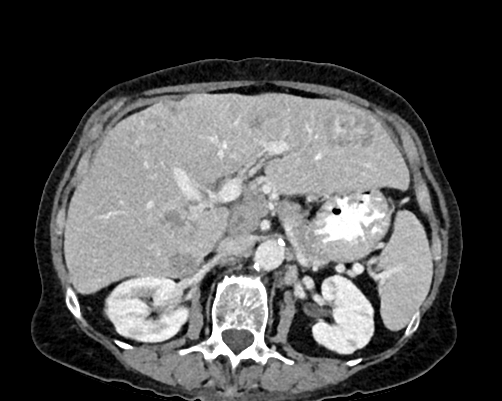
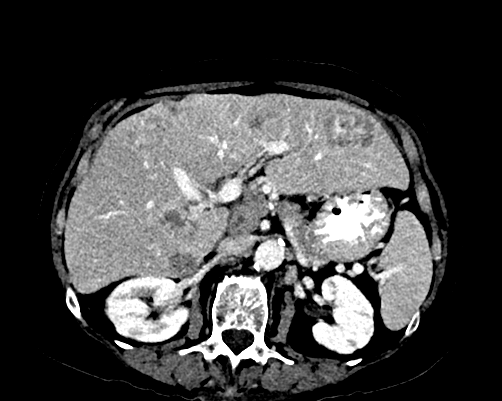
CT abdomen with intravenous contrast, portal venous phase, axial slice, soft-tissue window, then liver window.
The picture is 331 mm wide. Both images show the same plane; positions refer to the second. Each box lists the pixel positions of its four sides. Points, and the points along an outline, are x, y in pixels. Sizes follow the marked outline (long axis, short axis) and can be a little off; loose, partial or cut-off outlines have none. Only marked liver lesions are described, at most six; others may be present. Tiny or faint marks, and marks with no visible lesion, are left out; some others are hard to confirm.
There are five marked areas on this slice; they are parts of four liver lesions. (1) 36 by 28 mm mildly hypoattenuating lesion in the left lobe, within left=324, top=106, right=373, bottom=147. (2a) Hypoattenuating part, in the liver, at (175, 220). This slice passes near its upper end. (2b) Hypoattenuating part, in the liver, at (183, 264). This slice passes near its upper end. (3) Hypoattenuating lesion in the left lobe, at (256, 120). It is larger on the slices above. (4) Slightly hypoattenuating lesion in the liver, at (178, 107). Lesion 1 is hypoattenuating to the liver parenchyma by about 15 HU (115 versus 130 HU). It shows heterogeneous contrast enhancement, from about 85 to 155 HU.